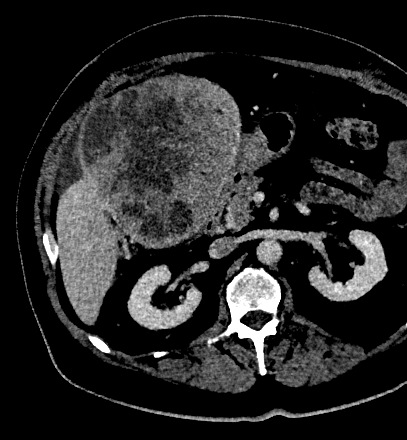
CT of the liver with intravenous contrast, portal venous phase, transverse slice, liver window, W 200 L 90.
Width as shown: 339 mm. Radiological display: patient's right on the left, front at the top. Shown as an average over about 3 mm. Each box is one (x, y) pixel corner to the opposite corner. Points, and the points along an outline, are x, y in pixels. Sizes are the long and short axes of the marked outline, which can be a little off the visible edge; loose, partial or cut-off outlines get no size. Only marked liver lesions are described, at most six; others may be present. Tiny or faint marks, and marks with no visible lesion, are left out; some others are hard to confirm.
On this image: Rounded hypoattenuating lesion in the liver, subcapsular, about 14.6 x 13.0 cm. Its attenuation is about 50 HU; the adjacent liver is about 100 HU. It is partially enhancing, ranging from about 15 to 85 HU. Position: (80, 77) to (236, 243).
Impression: Rounded hypoattenuating lesion, 14.6 cm, in the liver.